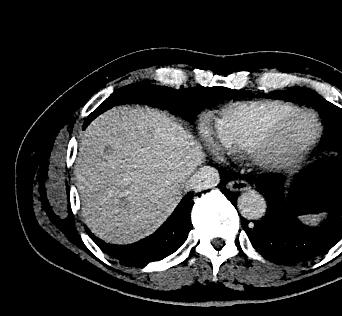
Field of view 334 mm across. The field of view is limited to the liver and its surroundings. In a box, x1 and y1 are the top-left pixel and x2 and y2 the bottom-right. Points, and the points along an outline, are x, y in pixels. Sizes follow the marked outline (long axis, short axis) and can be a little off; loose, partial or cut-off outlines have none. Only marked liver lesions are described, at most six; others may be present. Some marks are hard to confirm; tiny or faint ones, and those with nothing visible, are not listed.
Portal venous CT of the liver, axial slice, liver window.
{"findings": "A hypoattenuating focal lesion is seen in the right liver lobe; it measures about 8 mm on this slice. At this size it is too small to characterize.", "position": "It lies within x1=104 y1=146 x2=111 y2=153.", "impression": "Hypoattenuating focal lesion in the right liver lobe, up to 8 mm here."}